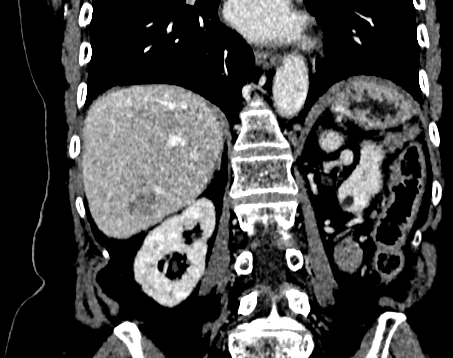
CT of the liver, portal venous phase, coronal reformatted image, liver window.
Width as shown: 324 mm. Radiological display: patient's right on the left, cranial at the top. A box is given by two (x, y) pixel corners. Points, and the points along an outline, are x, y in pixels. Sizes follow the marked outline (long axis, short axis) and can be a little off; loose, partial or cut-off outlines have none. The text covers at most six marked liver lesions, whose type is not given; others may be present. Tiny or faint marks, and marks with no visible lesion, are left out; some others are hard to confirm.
- Findings: A hypoattenuating focal lesion is seen in the right lobe; it measures about 1.9 x 1.6 cm on this plane.
- Appearance: Its attenuation is about 80 HU; the adjacent liver is about 105 HU.
- Position: (140, 193) (152, 194) (153, 200) (149, 204) (149, 213) (140, 213) (137, 210) (130, 209) (129, 207) (129, 203) (131, 203) (137, 194).
- Impression: Hypoattenuating focal lesion, 1.9 cm, in the right lobe.